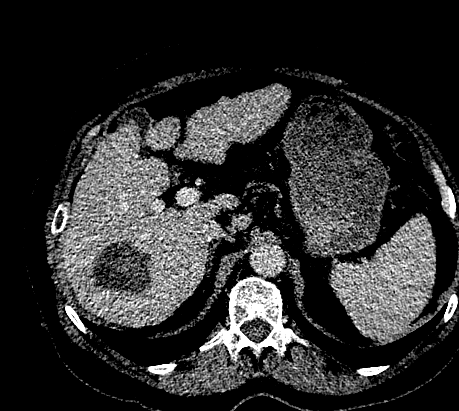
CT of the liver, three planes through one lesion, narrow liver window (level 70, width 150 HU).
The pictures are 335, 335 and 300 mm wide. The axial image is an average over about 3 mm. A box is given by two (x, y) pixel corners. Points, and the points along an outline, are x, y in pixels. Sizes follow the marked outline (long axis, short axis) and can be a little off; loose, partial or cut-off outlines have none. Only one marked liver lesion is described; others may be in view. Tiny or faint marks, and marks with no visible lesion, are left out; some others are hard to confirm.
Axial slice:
A hypoattenuating lesion is seen in the right lobe, posteriorly; it measures about 45 by 42 mm on this slice. It measures about 30 HU against about 80 HU in the liver around it. Its bounding box is (92, 242)-(150, 293).
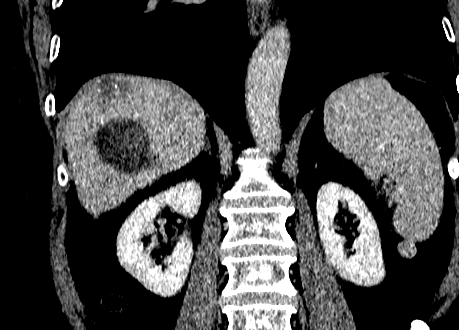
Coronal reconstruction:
50 by 39 mm. It lies within (92, 119)-(156, 173).
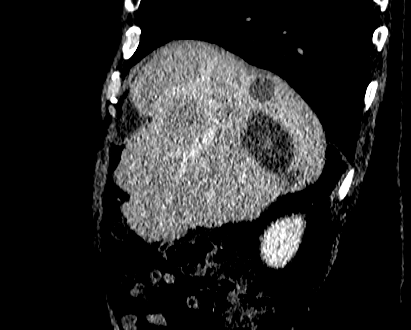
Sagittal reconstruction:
61 by 33 mm. It lies within (242, 111)-(299, 185).
IMPRESSION: The lesion is 5.0 x 4.5 x 5.6 cm in extent (transverse x anteroposterior x craniocaudal), about 40 mL.